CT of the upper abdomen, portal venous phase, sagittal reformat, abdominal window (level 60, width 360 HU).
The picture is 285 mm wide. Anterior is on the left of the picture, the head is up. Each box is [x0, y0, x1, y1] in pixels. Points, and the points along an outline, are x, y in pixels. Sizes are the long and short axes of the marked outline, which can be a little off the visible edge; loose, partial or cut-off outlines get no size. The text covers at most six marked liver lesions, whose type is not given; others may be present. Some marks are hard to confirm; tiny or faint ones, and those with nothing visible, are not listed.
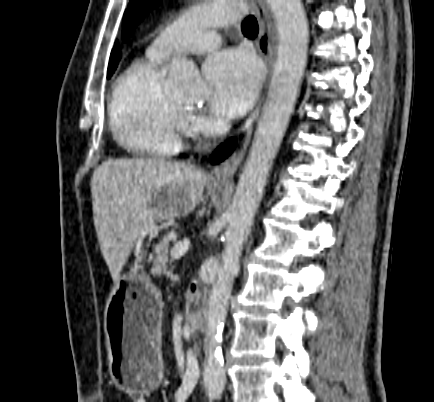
Description: There is a hypoattenuating focal lesion mostly in the left hepatic lobe, abutting the liver capsule, measuring about 2.8 x 2.2 cm. Its attenuation is about 55 HU; the adjacent liver is about 110 HU. It enhances only in part, measuring from about 25 to 80 HU. Location on the image: [149, 183, 190, 215].
Impression: Hypoattenuating focal lesion mostly in the left hepatic lobe, up to 2.8 cm here.